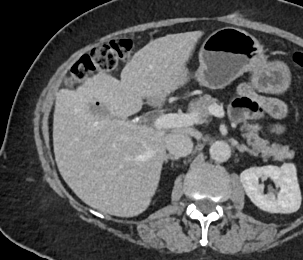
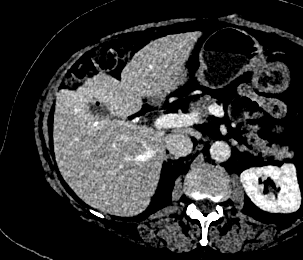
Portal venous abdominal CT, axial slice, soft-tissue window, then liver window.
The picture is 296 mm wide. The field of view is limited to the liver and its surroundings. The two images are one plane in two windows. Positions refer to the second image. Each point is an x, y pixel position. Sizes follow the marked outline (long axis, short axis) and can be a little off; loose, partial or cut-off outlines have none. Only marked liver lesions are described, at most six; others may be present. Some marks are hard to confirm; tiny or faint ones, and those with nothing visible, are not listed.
On this image: Hypoattenuating, poorly enhancing lesion in the right lobe, about 20 x 13 mm. It measures about 45 HU against about 100 HU in the liver around it.
Conclusion: Hypoattenuating, poorly enhancing lesion in the right lobe, up to 2.0 cm here.